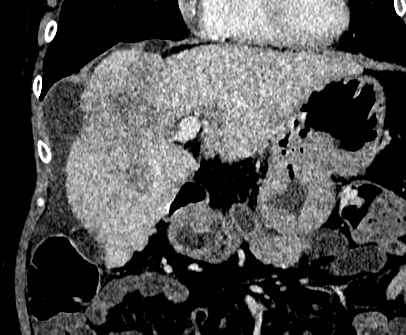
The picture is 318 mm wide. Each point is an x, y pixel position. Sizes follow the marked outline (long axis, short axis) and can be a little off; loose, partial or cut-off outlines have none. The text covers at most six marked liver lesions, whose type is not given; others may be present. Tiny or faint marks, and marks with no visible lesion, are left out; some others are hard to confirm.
Portal venous liver CT, coronal reconstruction, narrow liver window (level 50, width 160 HU).
Two focal liver lesions are marked on this plane. (1) Large faintly hypoattenuating lesion, in the liver, at (127, 109). (2) Hypoattenuating lesion in the left lobe, at (213, 114). Lesion 1 is hypoattenuating to the liver parenchyma by about 15 HU (55 versus 70 HU). It may consist of adjoining lesions.